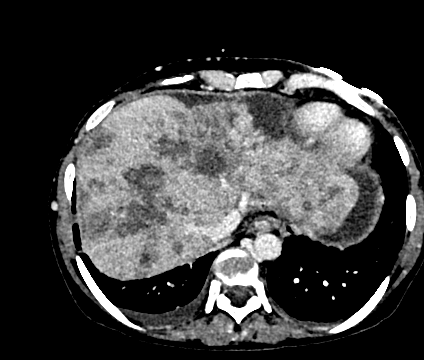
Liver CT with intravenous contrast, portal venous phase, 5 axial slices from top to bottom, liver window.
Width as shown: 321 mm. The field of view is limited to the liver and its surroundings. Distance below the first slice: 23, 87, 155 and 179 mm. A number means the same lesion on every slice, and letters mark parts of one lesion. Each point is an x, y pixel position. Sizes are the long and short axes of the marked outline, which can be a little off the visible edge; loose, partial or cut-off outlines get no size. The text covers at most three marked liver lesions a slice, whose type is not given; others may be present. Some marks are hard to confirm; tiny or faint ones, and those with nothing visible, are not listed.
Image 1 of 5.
There are at least ten marked areas on this slice; they are parts of at least three liver lesions. (1a) Large lobulated hypoattenuating part, mainly in the left lobe, at (203, 145). (1b) Hypoattenuating part, 8.2 x 5.7 cm overall, mostly in the right hepatic lobe, at (148, 205). (2) 2.3 x 1.4 cm poorly enhancing, hypoattenuating lesion in the right liver lobe, at (102, 138). Part 1a's attenuation is about 70 HU; the adjacent liver is about 95 HU. It enhances only in part, measuring from about 35 to 100 HU.
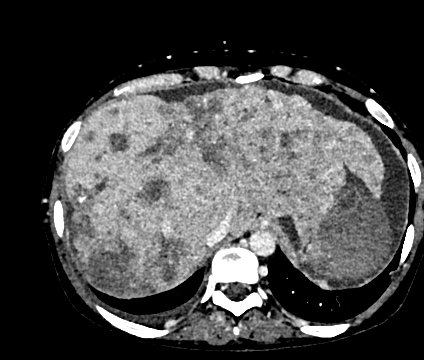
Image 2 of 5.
This slice shows at least ten marked areas, which belong to at least five liver lesions. (1a) Large slightly hypoattenuating part mainly in the left lobe, at (274, 156). (1b) Large hypoattenuating, poorly enhancing part, in the right lobe, subcapsular, at (119, 269). (1c) Hypoattenuating part mostly in the right hepatic lobe, at (155, 191). Part 1a's attenuation is about 80 HU; the adjacent liver is about 95 HU. It shows heterogeneous contrast enhancement, from about 50 to 105 HU.
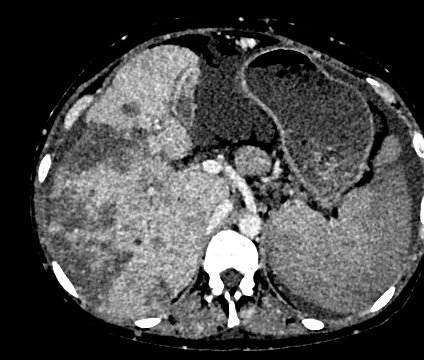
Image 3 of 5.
There are at least six marked areas on this slice; they are parts of at least three liver lesions. (1a) Large hypoattenuating, poorly enhancing part, in the right lobe, at (71, 210). (1b) Large hypoattenuating part, mainly in the right lobe, at (116, 148). (1c) Hypoattenuating, poorly enhancing part, in the right hepatic lobe, posteriorly, at (161, 291). Part 1a is hypoattenuating to the liver parenchyma by about 35 HU (55 versus 90 HU). It could be a cluster of lesions or two adjacent lesions that have merged.
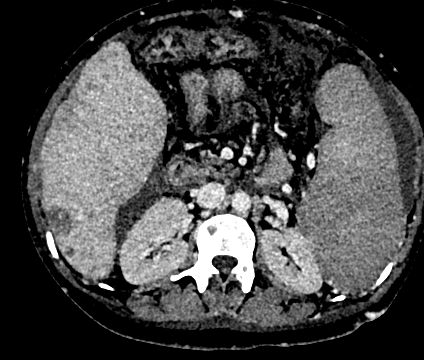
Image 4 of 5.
Four focal liver lesions are marked on this slice. (3) 2.3 x 1.9 cm rounded poorly enhancing, hypoattenuating lesion in the right lobe, at (61, 220). (4) Hypoattenuating focal lesion in the right lobe, toward the front, at (67, 108). (5) Hypoattenuating focal lesion, 0.7 cm, in the right liver lobe, posteriorly, at (70, 251). Lesion 5 is too small to characterize. Lesion 3 is hypoattenuating to the liver parenchyma by about 40 HU (55 versus 95 HU).
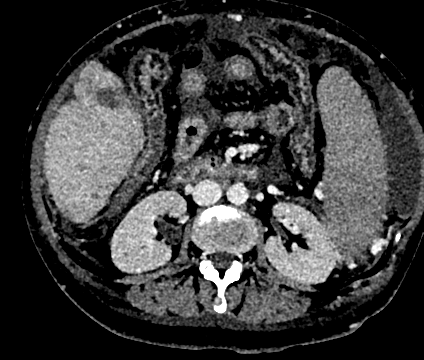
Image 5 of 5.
(4) This slice shows a lobulated hypoattenuating, poorly enhancing lesion mostly in the right hepatic lobe. Its attenuation is about 45 HU; the adjacent liver is about 90 HU. Its outline is notched, as when neighboring lesions touch. Location on the image: (109, 97).
Impression: More than 15 liver lesions are marked in the scan in both lobes.